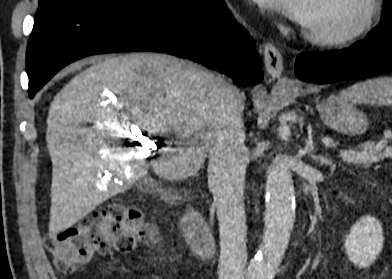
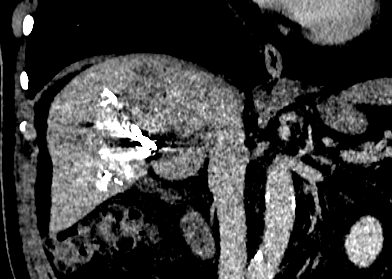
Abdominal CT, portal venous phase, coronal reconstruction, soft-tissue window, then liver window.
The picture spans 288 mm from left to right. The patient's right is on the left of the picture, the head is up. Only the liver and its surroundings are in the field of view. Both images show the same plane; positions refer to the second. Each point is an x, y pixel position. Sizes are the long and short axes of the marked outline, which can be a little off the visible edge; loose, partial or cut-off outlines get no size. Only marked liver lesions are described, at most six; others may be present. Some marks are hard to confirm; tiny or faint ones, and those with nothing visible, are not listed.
- Findings: Lobulated hypoattenuating mass in the right hepatic lobe.
- Appearance: It measures about 60 HU against about 80 HU in the liver around it. It could be a cluster of lesions or two adjacent lesions that have merged.
- Position: It lies at (139, 95).
- Impression: Lobulated hypoattenuating mass in the right hepatic lobe on this plane.